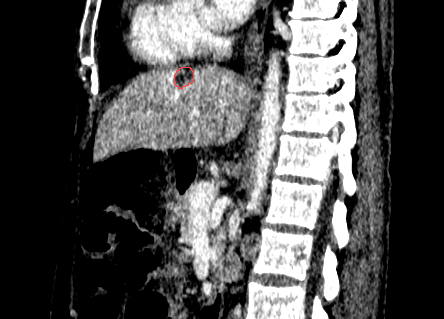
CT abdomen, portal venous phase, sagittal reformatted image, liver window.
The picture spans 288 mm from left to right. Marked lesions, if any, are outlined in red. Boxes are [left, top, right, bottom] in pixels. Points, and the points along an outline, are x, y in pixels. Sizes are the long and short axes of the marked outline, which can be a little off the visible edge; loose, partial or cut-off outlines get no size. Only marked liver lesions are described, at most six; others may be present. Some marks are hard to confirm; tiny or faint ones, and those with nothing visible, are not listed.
Description: This plane shows a hypoattenuating, poorly enhancing lesion in the left hepatic lobe, about 14 by 11 mm. It is hypoattenuating to the liver parenchyma by about 70 HU (50 versus 120 HU). It is well defined.
Summary: Hypoattenuating, poorly enhancing lesion, 1.4 cm, in the left hepatic lobe.